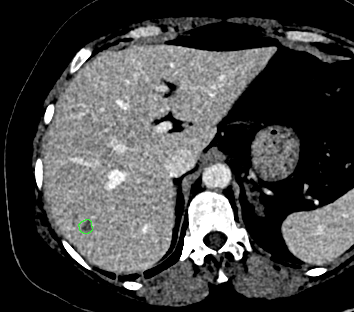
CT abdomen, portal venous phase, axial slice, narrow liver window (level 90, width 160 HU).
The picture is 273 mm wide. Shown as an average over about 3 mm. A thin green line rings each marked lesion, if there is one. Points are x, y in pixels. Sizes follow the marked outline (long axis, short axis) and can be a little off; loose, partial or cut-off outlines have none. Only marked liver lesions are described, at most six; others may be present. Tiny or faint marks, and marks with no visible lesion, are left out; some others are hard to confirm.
- Findings: A poorly enhancing, hypoattenuating lesion is seen in the right lobe, posteriorly; it measures about 1.0 x 1.0 cm on this slice.
- Appearance: It measures about 60 HU against about 100 HU in the liver around it.
- Impression: Poorly enhancing, hypoattenuating lesion in the right lobe, 1.0 cm on this slice.